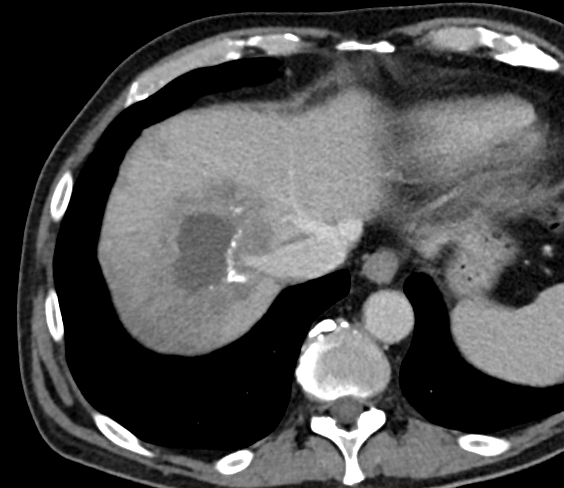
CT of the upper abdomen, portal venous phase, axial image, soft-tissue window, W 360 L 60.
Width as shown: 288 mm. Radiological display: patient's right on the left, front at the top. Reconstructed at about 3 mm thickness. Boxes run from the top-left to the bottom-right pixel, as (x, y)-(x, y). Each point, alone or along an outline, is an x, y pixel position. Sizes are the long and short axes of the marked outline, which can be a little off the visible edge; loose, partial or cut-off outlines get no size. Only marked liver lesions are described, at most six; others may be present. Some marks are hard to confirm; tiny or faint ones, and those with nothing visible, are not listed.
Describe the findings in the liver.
A large hypoattenuating lesion is seen mainly in the right lobe.
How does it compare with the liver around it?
Its attenuation is about 60 HU; the adjacent liver is about 100 HU. Its attenuation is heterogeneous, from about 20 to 95 HU.
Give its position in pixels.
Location on the image: (204, 252).